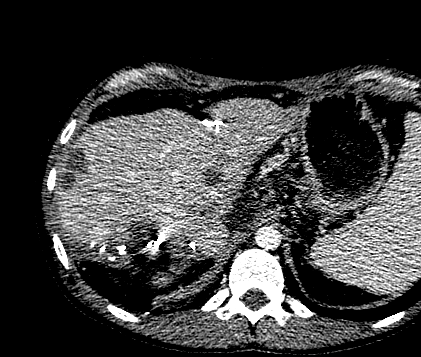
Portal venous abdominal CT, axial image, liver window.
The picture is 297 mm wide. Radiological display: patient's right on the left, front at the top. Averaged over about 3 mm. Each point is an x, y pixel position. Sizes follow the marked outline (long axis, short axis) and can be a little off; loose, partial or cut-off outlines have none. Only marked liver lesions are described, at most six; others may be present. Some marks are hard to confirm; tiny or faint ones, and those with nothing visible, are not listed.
- Findings: At least three marked liver lesions are seen on this slice. (1) 30 x 17 mm poorly enhancing, hypoattenuating mass lesion in the liver, at (76, 163). (2) Hypoattenuating focal lesion in the liver, at (138, 232). It is larger on the slices above. (3) Round hypoattenuating, poorly enhancing lesion, in the liver, at (213, 178). It is larger on the slices above.
- Appearance: Lesion 1 is hypoattenuating to the liver parenchyma by about 40 HU (50 versus 90 HU).
- Impression: Multiple liver lesions. All are hypoattenuating to the liver.